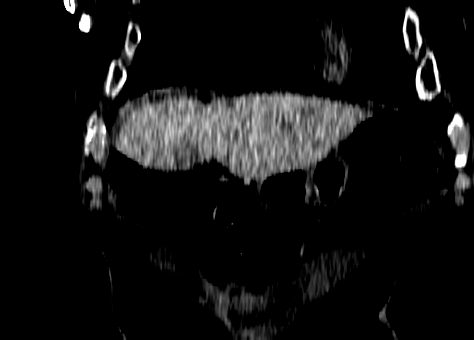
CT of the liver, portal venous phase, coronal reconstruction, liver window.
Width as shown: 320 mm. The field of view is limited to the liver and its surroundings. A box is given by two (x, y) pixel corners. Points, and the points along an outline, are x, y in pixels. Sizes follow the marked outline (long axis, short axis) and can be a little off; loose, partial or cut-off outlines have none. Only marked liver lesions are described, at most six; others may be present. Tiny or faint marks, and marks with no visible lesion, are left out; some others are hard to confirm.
Findings: This plane shows a hypoattenuating lesion in the liver, about 21 by 17 mm. It is hypoattenuating to the liver parenchyma by about 30 HU (85 versus 115 HU). Position: (174, 141)-(199, 165).
Summary: Hypoattenuating lesion in the liver, 2.1 cm on this plane.